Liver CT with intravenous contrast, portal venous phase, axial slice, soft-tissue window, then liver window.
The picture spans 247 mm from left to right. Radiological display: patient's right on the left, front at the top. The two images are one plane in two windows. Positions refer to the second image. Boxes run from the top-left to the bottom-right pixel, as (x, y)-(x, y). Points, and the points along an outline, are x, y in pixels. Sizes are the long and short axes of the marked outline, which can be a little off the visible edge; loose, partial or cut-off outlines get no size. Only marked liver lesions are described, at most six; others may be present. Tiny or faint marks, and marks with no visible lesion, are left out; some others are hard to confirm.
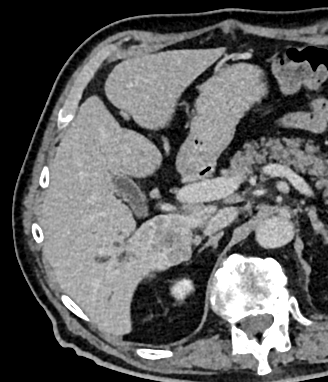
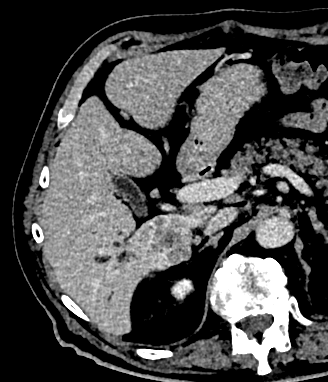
This slice shows a hypoattenuating mass in the right liver lobe. It is larger on the slices above. It is hypoattenuating to the liver parenchyma by about 25 HU (80 versus 105 HU). It shows heterogeneous contrast enhancement, from about 50 to 110 HU. Location on the image: (168, 240).